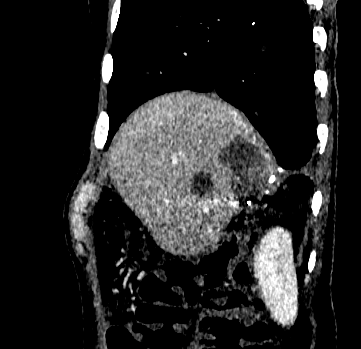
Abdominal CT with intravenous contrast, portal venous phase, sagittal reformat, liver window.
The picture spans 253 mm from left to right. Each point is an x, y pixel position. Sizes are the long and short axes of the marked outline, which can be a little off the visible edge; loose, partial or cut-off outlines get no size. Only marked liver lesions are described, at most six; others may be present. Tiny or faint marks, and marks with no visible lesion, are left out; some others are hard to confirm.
Findings: Two focal liver lesions are marked on this plane. (1) 42 by 32 mm hypoattenuating, poorly enhancing lesion in the right liver lobe, toward the back, at (242, 159). (2) Hypoattenuating focal lesion, 19 by 15 mm, in the right hepatic lobe, at (201, 183). Lesion 1's attenuation is about 45 HU; the adjacent liver is about 95 HU.
Impression: Multiple liver lesions in the right lobe, up to 4.2 cm here.